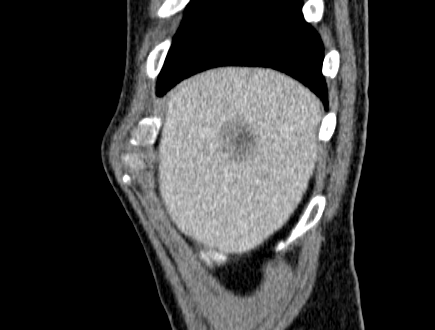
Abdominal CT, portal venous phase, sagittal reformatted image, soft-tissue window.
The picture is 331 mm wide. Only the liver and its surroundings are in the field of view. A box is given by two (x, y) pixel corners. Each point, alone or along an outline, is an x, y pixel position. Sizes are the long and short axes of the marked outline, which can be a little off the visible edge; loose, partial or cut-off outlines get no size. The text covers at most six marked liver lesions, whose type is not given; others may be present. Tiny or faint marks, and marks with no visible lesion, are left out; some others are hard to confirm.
Findings: A hypoattenuating lesion is seen in the right liver lobe; it measures about 3.6 x 2.9 cm on this plane. It is hypoattenuating to the liver parenchyma by about 50 HU (60 versus 110 HU). It enhances only in part, measuring from about 25 to 90 HU. Position: (218, 117)-(257, 162).
Impression: Hypoattenuating lesion, 3.6 cm, in the right liver lobe.